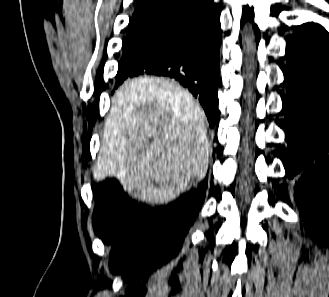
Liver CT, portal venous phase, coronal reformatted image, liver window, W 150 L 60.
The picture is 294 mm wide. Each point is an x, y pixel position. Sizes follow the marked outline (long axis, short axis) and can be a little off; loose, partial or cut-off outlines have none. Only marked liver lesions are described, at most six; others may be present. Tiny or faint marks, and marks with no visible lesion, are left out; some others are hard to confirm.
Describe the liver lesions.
A large slightly hypoattenuating lesion is seen in the right liver lobe, subcapsular.
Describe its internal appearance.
It measures about 80 HU against about 95 HU in the liver around it.
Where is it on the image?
Position: (164, 158).